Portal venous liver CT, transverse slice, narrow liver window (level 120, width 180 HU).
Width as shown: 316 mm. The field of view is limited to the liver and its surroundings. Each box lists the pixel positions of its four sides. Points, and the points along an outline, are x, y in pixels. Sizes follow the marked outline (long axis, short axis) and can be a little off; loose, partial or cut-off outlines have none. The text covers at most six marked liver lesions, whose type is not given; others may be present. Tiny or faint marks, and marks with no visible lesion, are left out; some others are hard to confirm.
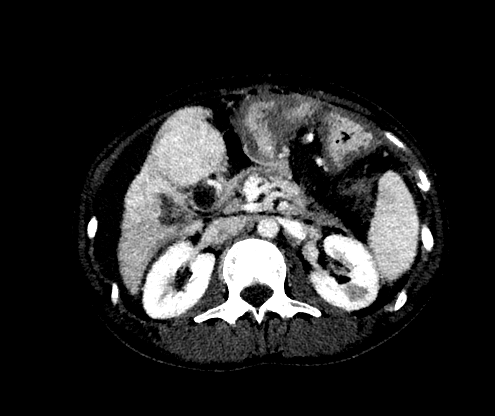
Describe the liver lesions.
Oval hypoattenuating lesion in the right hepatic lobe, about 27 by 18 mm.
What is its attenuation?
It is hypoattenuating to the liver parenchyma by about 70 HU (85 versus 155 HU).
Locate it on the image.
It lies within left=156, top=193, right=190, bottom=229.